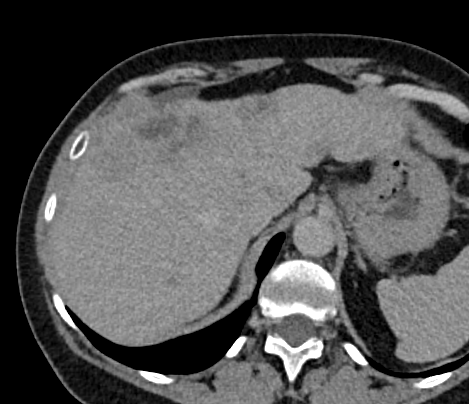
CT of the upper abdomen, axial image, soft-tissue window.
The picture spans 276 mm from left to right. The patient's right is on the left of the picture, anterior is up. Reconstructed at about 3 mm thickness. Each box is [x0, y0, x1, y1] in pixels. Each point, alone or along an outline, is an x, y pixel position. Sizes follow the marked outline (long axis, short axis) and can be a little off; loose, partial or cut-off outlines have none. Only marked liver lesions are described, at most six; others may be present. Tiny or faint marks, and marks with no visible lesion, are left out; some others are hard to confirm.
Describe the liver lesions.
At least three marked liver lesions are seen on this slice. (1) Large lobulated hypoattenuating mass mainly in the right lobe, at (171, 137). This slice passes near its upper end. (2) 22 by 11 mm hypoattenuating lesion in the left liver lobe, within [237, 99, 272, 118]. (3) 5 mm hypoattenuating lesion in the right liver lobe, toward the back, within [168, 277, 176, 284]. Lesion 3 is too small to characterize.
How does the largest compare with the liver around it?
Lesion 1 measures about 55 HU against about 75 HU in the liver around it. Its outline is notched, as when neighboring lesions touch.